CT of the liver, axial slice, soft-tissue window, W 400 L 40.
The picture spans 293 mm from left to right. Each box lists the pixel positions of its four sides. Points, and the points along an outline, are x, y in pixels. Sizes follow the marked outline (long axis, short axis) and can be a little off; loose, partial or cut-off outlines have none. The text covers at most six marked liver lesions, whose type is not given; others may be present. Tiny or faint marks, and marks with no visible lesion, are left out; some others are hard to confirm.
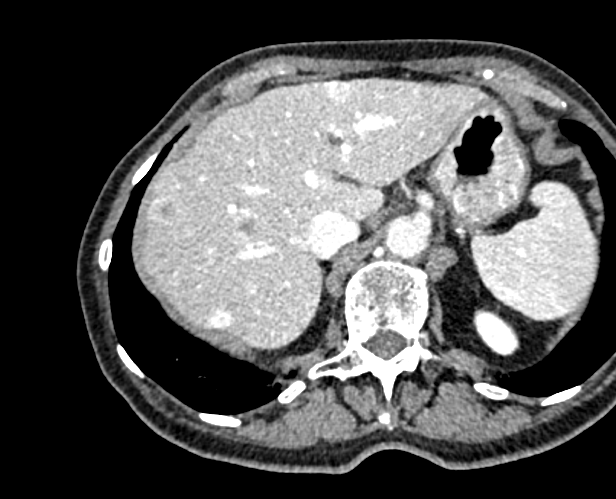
This slice shows four marked liver lesions. (1) Round hyperattenuating focal lesion, 10 by 9 mm, in the right hepatic lobe, within left=211, top=309, right=230, bottom=327. (2) Hypoattenuating lesion in the right liver lobe, at (166, 210). (3) 8 mm hypoattenuating lesion in the right lobe, within left=240, top=220, right=255, bottom=234. (4) Hyperattenuating lesion, in the left hepatic lobe, at (337, 89). Lesion 1 measures about 230 HU against about 140 HU in the liver around it.